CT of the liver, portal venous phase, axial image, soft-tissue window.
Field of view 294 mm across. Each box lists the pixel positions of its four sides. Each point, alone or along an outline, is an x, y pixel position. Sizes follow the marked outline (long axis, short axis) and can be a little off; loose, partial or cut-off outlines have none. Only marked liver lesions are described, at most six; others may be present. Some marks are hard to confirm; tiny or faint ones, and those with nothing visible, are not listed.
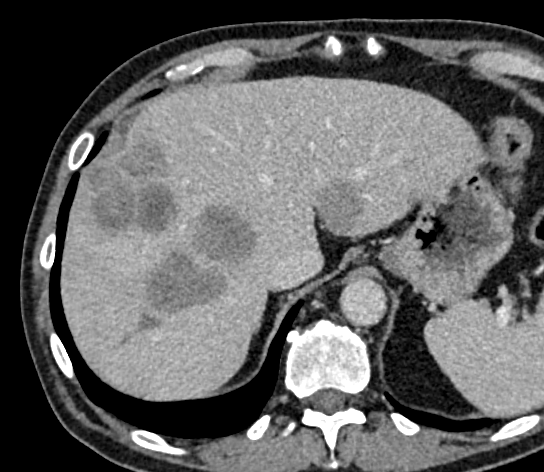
Findings: Three marked liver lesions are seen on this slice. (1) Large hypoattenuating mass, in the right hepatic lobe, at (125, 184). It is larger on the slices below. (2) Lobulated poorly enhancing, hypoattenuating mass lesion, 71 x 36 mm overall, mostly in the right hepatic lobe, within left=145, top=205, right=256, bottom=313. (3) Rounded hypoattenuating lesion, 30 x 26 mm, mainly in the left lobe, subcapsular, within left=316, top=180, right=364, bottom=233. Lesion 1's attenuation is about 55 HU; the adjacent liver is about 100 HU. It is partially enhancing, ranging from about 25 to 90 HU.
Impression: Three liver lesions in both lobes, the largest 7.1 cm on this slice. All are hypoattenuating to the liver.